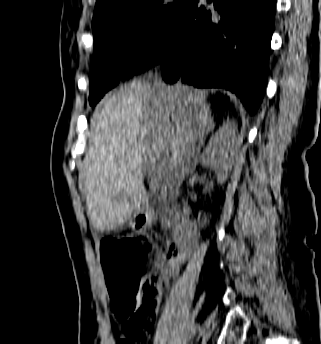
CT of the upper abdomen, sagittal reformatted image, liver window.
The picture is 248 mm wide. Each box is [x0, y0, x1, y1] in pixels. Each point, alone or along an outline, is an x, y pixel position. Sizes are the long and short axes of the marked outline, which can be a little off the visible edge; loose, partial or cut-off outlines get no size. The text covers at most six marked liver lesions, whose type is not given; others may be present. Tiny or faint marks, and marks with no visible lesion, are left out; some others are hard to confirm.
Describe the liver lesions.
This plane shows a lobulated mass lesion mainly in the right lobe.
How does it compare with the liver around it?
It could be a cluster of lesions or two adjacent lesions that have merged.
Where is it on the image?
Position: (181, 121).